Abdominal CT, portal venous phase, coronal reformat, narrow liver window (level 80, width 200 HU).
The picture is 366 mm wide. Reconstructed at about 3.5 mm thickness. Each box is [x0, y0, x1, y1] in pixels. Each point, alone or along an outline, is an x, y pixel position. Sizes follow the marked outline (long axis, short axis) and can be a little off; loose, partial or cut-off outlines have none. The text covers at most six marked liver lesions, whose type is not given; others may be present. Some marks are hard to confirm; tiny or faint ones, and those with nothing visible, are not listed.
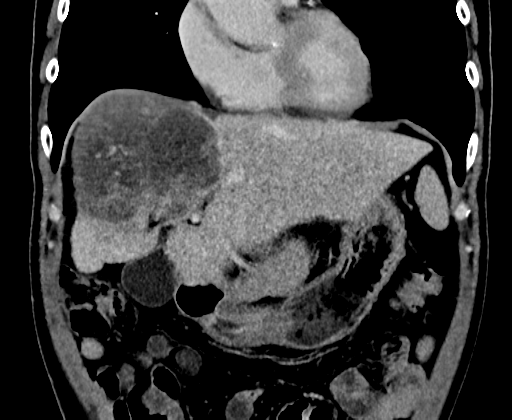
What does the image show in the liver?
There is a large hypoattenuating, poorly enhancing mass mainly in the right lobe.
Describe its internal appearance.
Its attenuation is about 45 HU; the adjacent liver is about 95 HU.
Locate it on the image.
Location on the image: (144, 153).